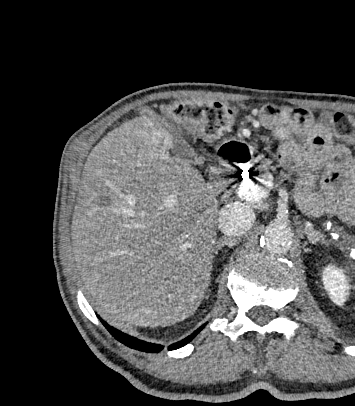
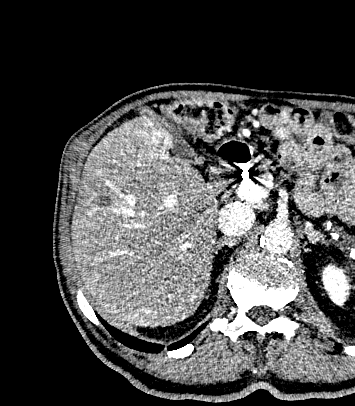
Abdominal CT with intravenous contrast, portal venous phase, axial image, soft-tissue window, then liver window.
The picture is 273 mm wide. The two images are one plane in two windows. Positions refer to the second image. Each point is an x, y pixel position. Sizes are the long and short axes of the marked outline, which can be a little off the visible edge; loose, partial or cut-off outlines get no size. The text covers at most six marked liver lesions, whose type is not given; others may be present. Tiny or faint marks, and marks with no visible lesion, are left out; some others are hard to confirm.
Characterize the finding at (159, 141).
Hyperattenuating lesion in the liver. Its attenuation is about 105 HU; the adjacent liver is about 75 HU.
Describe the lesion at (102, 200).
Oval hypoattenuating focal lesion in the right hepatic lobe, about 11 by 8 mm. It is hypoattenuating to the liver parenchyma by about 45 HU (35 versus 80 HU).